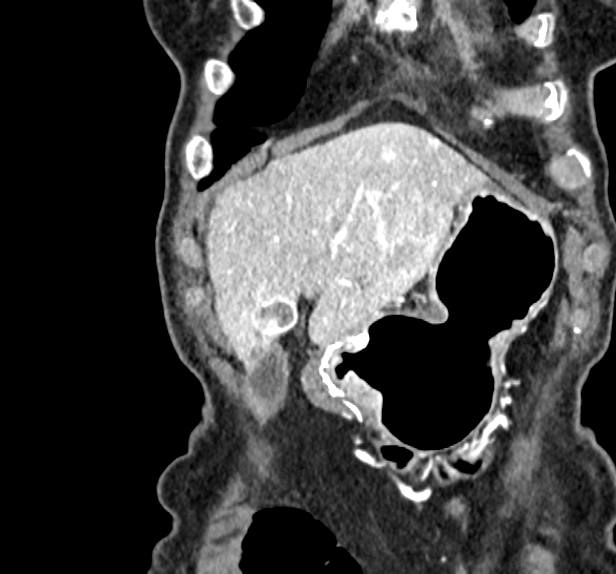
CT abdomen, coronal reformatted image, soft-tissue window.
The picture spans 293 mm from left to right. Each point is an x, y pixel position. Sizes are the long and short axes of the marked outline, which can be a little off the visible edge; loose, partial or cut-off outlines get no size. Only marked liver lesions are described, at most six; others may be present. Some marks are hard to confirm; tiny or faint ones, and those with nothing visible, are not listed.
On this image: This plane shows five marked areas, which belong to four liver lesions. (1) Hypoattenuating lesion, in the liver, at (271, 320). (2a) 1.7 x 1.4 cm hypoattenuating part in the left hepatic lobe, at (407, 257). (2b) Round hypoattenuating part, 1.1 x 0.9 cm, in the left liver lobe, at (425, 225). (3) Markedly hyperattenuating lesion, 0.6 cm, in the left lobe, at (388, 157). (4) 0.5 cm hyperattenuating focal lesion in the left liver lobe, abutting the liver capsule, at (434, 142). At this size, lesions 3 and 4 are too small to characterize. Lesion 1's attenuation is about 130 HU; the adjacent liver is about 155 HU.
Impression: Multiple liver lesions.